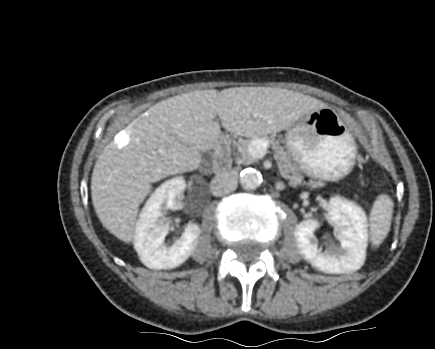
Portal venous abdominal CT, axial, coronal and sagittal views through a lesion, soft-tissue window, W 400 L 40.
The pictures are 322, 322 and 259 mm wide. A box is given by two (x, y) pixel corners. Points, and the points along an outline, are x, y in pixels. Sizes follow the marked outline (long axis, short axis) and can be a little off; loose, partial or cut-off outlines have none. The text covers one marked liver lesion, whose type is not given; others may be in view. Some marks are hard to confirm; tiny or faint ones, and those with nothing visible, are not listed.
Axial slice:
This slice shows a round markedly hyperattenuating lesion in the right hepatic lobe, about 12 by 11 mm. A markedly hyperattenuating focus of over 300 HU lies within it at (122, 139). It lies within (115, 132)-(129, 147).
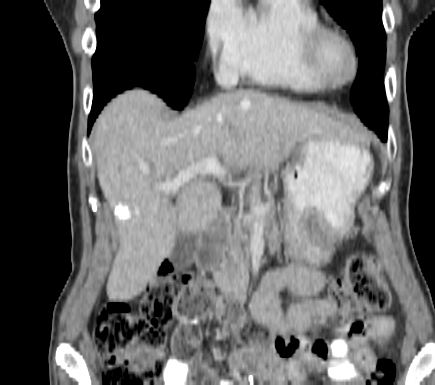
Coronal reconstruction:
14 by 11 mm. Location on the image: (115, 202)-(129, 218).
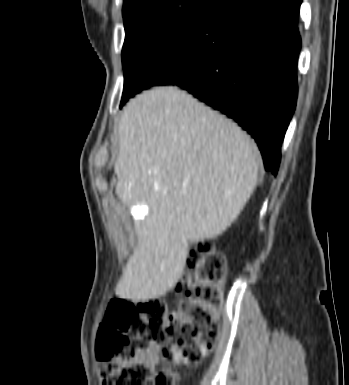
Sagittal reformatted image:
15 by 12 mm. Position: (132, 202)-(147, 218).
Impression: The lesion spans 11 mm transverse, 12 mm anteroposterior and 12 mm craniocaudal, volume about 0.94 mL.